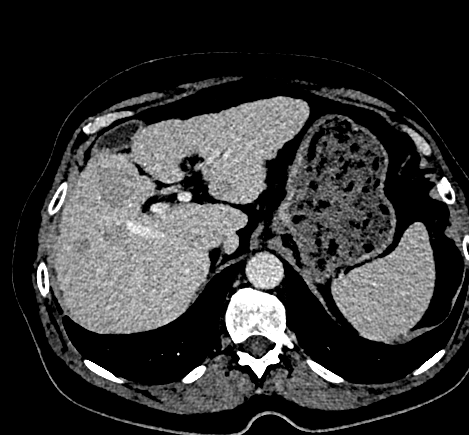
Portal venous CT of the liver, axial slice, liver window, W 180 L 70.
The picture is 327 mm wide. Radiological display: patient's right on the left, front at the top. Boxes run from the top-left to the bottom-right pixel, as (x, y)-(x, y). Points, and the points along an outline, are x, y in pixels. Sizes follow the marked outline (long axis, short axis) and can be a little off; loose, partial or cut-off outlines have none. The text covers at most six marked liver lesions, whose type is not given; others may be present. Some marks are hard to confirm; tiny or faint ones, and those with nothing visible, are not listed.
- Findings: This slice shows at least three marked liver lesions. (1) Round slightly hypoattenuating mass lesion, 3.0 x 2.8 cm, in the right hepatic lobe, outline (105, 168) (125, 169) (134, 176) (133, 192) (121, 207) (113, 207) (101, 198) (97, 176) (98, 172). (2) Ovoid faintly hypoattenuating lesion, 1.5 x 1.1 cm, in the right liver lobe, outline (117, 226) (123, 229) (123, 238) (120, 241) (114, 243) (106, 240) (104, 237) (105, 231). (3) Hypoattenuating focal lesion in the right lobe, at (81, 245). It is larger on the slices above.
- Appearance: Lesion 1 measures about 80 HU against about 90 HU in the liver around it.
- Impression: Multiple liver lesions in the right lobe, up to 3.0 cm here. All are hypoattenuating to the liver.